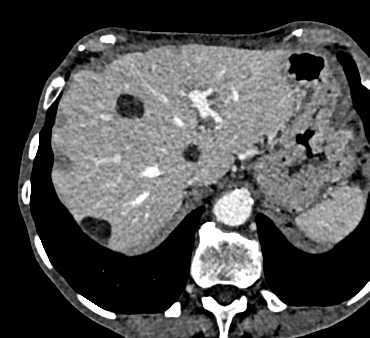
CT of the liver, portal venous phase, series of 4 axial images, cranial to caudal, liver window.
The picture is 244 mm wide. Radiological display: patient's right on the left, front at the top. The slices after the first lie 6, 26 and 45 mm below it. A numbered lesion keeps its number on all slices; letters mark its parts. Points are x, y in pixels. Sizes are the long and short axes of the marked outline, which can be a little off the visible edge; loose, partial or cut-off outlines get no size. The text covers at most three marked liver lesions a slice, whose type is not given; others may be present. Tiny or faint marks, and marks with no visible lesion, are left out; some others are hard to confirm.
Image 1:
Three focal liver lesions are marked on this slice. (1) Oval hypoattenuating focal lesion, 22 x 15 mm, in the right lobe, toward the back, at (99, 230). (2) 19 x 15 mm hypoattenuating lesion in the liver, at (128, 106). (3) Hypoattenuating focal lesion, 12 x 11 mm, in the liver, at (191, 153). Lesion 1 measures about 25 HU against about 120 HU in the liver around it. Its margin is well defined.
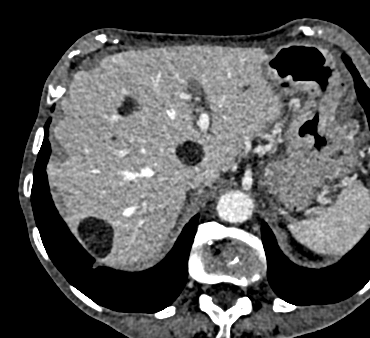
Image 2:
This slice shows five marked liver lesions. (1) 28 x 20 mm hypoattenuating focal lesion in the right liver lobe, posteriorly, subcapsular, at (97, 234). (3) 18 x 16 mm hypoattenuating lesion in the liver, at (190, 153). (2) 13 x 11 mm hypoattenuating lesion in the liver, at (129, 105). Lesion 1 measures about 25 HU against about 120 HU in the liver around it. It is well defined.
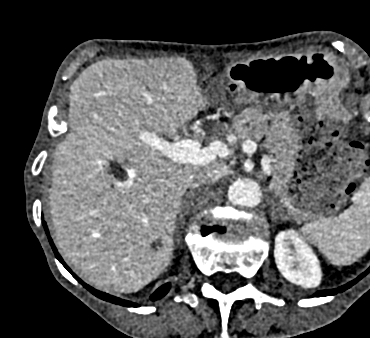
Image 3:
Two marked liver lesions are seen on this slice. (4) Hypoattenuating focal lesion, in the right hepatic lobe, at (117, 169). (5) Hypoattenuating focal lesion, 7 mm, in the right liver lobe, toward the back, at (156, 245). Lesion 5 is too small to characterize. Lesion 4's attenuation is about 40 HU; the adjacent liver is about 120 HU. It is well defined.
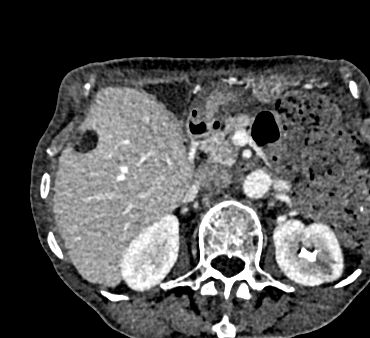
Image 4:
(6) This slice shows an oval hypoattenuating lesion in the right liver lobe, about 19 x 14 mm. It measures about 35 HU against about 130 HU in the liver around it. It is well circumscribed.
IMPRESSION: More than 15 liver lesions are marked in the scan in both lobes. The largest is 2.4 x 2.6 x 2.0 cm in extent (transverse x anteroposterior x craniocaudal), about 5.6 mL.